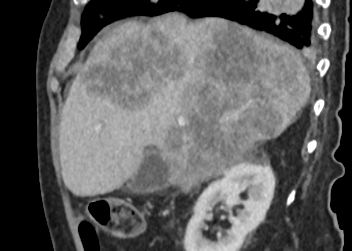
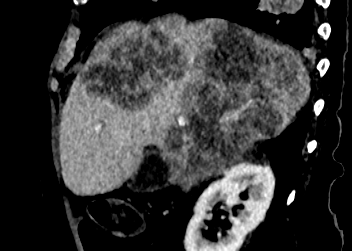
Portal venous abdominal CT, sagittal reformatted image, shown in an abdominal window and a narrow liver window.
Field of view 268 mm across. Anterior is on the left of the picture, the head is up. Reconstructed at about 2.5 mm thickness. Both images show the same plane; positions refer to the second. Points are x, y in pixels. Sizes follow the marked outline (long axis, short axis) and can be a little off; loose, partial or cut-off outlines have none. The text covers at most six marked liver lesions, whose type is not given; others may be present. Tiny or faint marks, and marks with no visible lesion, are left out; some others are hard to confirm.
FINDINGS: This plane shows two marked areas that join into one lesion outside it. (1a) Large hypoattenuating part, in the right liver lobe, at (236, 101). (1b) 80 by 58 mm hypoattenuating part mostly in the right hepatic lobe, at (133, 70). Part 1a is hypoattenuating to the liver parenchyma by about 45 HU (60 versus 105 HU). It is partially enhancing, ranging from about 35 to 95 HU.